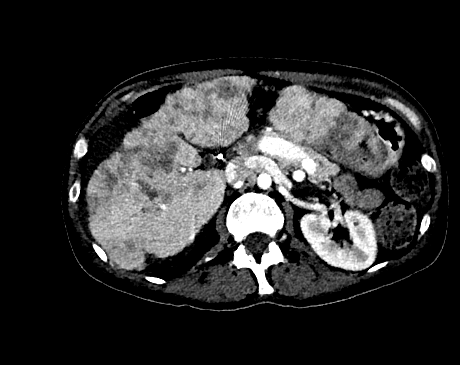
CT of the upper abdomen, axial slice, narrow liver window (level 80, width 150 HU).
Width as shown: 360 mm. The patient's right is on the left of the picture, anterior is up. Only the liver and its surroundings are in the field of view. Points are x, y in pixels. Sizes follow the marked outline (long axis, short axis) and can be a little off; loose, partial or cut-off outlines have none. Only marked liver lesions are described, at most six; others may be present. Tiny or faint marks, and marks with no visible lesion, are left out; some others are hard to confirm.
{"findings": "There are at least six marked areas on this slice; they are parts of at least four liver lesions. (1a) Large hypoattenuating part in the right lobe, at (157, 154). (2) Hypoattenuating mass mostly in the left hepatic lobe, at (340, 129). It is larger on the slices above. (1b) Hypoattenuating part, in the right liver lobe, at (157, 196). (3) Round hypoattenuating focal lesion, 17 by 16 mm, in the left hepatic lobe, at (225, 91). (1c) Hypoattenuating part, in the right lobe, at (200, 187). (4) Hypoattenuating focal lesion in the right hepatic lobe, posteriorly, at (130, 245). This slice passes near its lower end.", "appearance": "Part 1a's attenuation is about 80 HU; the adjacent liver is about 100 HU. It could be a cluster of lesions or two adjacent lesions that have merged.", "impression": "Multiple liver lesions in both lobes. All are hypoattenuating to the liver."}